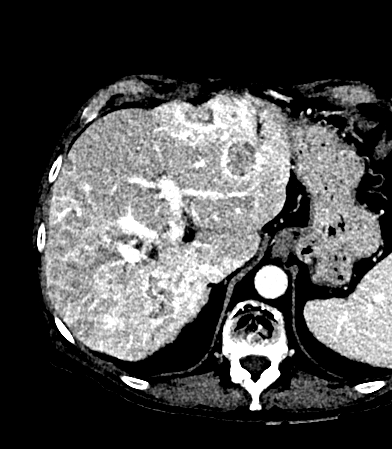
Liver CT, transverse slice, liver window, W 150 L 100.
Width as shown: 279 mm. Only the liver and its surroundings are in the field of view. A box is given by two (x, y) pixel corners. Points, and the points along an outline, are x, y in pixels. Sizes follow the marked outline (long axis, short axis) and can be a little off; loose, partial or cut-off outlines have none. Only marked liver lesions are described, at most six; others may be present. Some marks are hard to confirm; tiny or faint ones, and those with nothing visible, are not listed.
At least three marked liver lesions are seen on this slice. (1) 2.4 x 2.2 cm hypoattenuating lesion in the left hepatic lobe, outline (235, 143) (248, 143) (255, 150) (255, 162) (253, 168) (243, 175) (232, 173) (227, 166) (228, 149) (232, 144). (2) Lobulated hypoattenuating focal lesion, in the right hepatic lobe, at (162, 297). (3) Ovoid hypoattenuating lesion, 2.3 x 1.7 cm, in the left lobe, subcapsular, outline (200, 101) (207, 102) (212, 109) (213, 120) (209, 124) (193, 122) (185, 117) (184, 108) (186, 106) (194, 105). Lesion 1's attenuation is about 115 HU; the adjacent liver is about 140 HU.